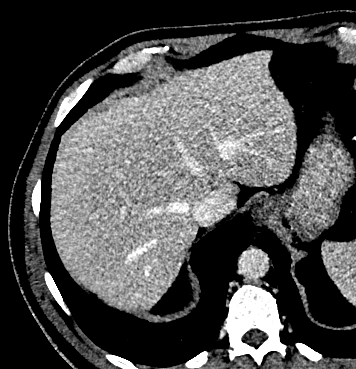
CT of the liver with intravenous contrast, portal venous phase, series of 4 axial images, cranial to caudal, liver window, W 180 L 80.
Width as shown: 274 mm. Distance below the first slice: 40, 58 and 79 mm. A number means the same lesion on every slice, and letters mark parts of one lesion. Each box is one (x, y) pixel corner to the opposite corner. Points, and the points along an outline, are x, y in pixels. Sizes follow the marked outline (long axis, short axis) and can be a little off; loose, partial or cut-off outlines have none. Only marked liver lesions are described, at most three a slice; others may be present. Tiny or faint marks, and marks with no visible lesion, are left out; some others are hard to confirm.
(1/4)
No marked lesion here. Liver attenuation is about 100 HU.
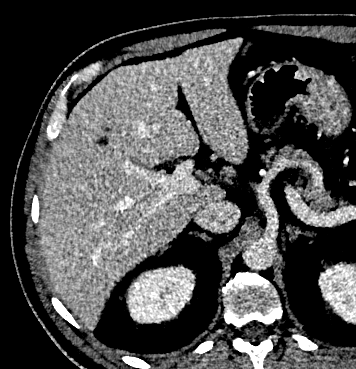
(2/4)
(1) There is a hypoattenuating lesion in the right lobe, measuring about 0.9 cm. It is too small to characterize. Position: (97, 136) to (107, 145).
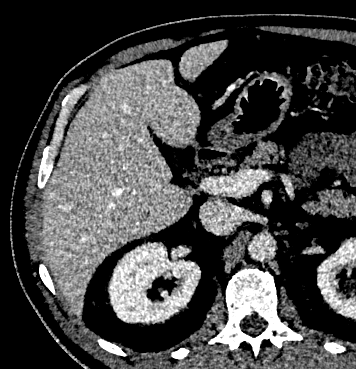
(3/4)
No focal liver lesion is marked on this slice. Liver attenuation is about 95 HU.
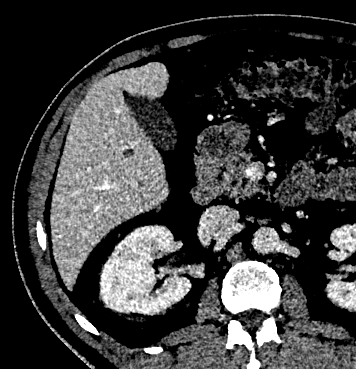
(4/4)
(2) A hypoattenuating focal lesion is seen in the right lobe; it measures about 0.8 x 0.6 cm on this slice. At this size it is too small to characterize. Its bounding box is (123, 149) to (133, 156).
Impression: Two liver lesions are marked in the scan in the right lobe.